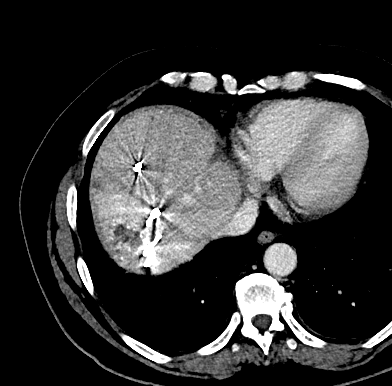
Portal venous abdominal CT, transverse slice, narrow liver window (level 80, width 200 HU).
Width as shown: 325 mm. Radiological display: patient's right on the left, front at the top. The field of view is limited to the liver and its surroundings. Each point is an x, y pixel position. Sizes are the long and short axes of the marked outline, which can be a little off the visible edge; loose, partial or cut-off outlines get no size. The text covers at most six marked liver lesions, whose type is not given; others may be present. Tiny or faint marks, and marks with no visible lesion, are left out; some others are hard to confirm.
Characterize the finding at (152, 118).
Hypoattenuating lesion in the liver.
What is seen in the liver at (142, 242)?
Large heterogeneous mass in the right hepatic lobe. It contains markedly hyperattenuating material (over 1000 HU).